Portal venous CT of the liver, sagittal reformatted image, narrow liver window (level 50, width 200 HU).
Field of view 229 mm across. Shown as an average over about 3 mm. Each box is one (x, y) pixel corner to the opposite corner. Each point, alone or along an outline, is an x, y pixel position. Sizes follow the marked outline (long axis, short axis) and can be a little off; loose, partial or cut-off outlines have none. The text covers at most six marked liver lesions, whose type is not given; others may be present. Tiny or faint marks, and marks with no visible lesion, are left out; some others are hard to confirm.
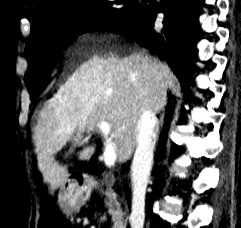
A large lobulated hyperattenuating mass lesion is seen in the left hepatic lobe. It measures about 105 HU against about 85 HU in the liver around it. Its outline is notched, as when neighboring lesions touch. Location on the image: (73, 105).